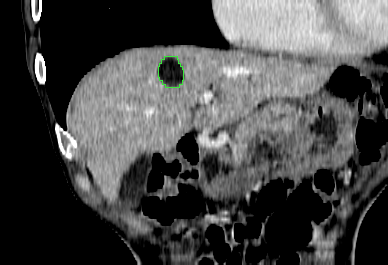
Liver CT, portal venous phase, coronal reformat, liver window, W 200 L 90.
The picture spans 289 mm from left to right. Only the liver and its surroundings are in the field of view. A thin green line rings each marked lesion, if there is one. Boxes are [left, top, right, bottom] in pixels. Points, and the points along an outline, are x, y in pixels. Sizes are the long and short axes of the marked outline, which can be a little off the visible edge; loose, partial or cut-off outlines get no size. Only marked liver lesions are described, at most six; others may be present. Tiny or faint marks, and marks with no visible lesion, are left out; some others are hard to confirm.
Findings: Hypoattenuating lesion in the liver, about 24 x 18 mm. Its attenuation is about 5 HU; the adjacent liver is about 105 HU. It is well defined.
Impression: Hypoattenuating lesion, 2.4 cm, in the liver.